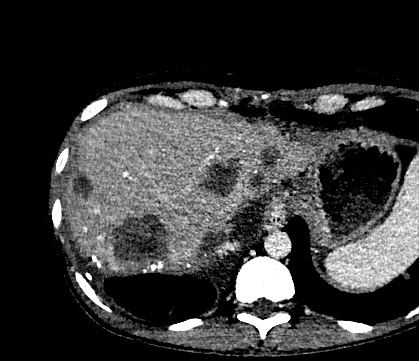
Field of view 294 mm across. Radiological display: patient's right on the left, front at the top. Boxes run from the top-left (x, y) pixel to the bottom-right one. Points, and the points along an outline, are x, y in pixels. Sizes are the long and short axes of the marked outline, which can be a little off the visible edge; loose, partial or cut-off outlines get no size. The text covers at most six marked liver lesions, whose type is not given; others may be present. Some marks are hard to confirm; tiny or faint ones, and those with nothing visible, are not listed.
CT abdomen, portal venous phase, axial image, liver window.
There are five marked areas on this slice; they are parts of three liver lesions. (1a) 45 by 39 mm hypoattenuating, poorly enhancing part in the right hepatic lobe, toward the back, within (109, 214) to (172, 268). (1b) Hypoattenuating, poorly enhancing part, 32 by 25 mm, in the liver, within (200, 159) to (242, 196). (2) Poorly enhancing, hypoattenuating focal lesion, 17 by 14 mm, in the right liver lobe, within (73, 174) to (92, 196). (1c) Poorly enhancing, hypoattenuating part, in the liver, at (257, 181). (3) 17 by 12 mm poorly enhancing, hypoattenuating focal lesion in the left hepatic lobe, within (261, 148) to (278, 169). Part 1a measures about 45 HU against about 95 HU in the liver around it.